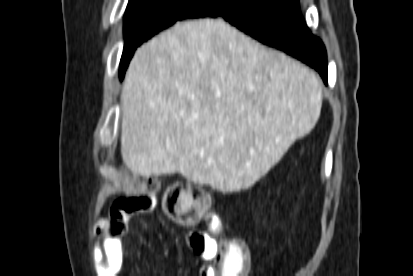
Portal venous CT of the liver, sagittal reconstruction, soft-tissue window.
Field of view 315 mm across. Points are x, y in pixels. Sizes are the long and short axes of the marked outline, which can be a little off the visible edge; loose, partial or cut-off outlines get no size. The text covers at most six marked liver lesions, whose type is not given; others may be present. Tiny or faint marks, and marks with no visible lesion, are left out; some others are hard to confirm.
This plane shows three marked liver lesions. (1) Hypoattenuating lesion in the right hepatic lobe, at (208, 79). (2) Hypoattenuating focal lesion, in the right lobe, at (219, 46). (3) Hypoattenuating lesion in the right lobe, at (183, 38). Lesion 1's attenuation is about 105 HU; the adjacent liver is about 125 HU.